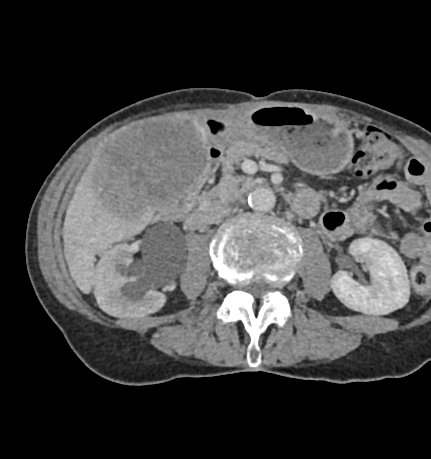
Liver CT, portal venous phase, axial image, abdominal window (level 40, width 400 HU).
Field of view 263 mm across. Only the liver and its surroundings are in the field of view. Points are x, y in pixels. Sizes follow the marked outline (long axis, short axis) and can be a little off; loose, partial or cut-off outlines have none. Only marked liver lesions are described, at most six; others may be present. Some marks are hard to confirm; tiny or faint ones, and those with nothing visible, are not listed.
There is a hypoattenuating, poorly enhancing mass mainly in the right lobe, subcapsular, measuring about 75 by 60 mm. It is hypoattenuating to the liver parenchyma by about 45 HU (45 versus 90 HU).